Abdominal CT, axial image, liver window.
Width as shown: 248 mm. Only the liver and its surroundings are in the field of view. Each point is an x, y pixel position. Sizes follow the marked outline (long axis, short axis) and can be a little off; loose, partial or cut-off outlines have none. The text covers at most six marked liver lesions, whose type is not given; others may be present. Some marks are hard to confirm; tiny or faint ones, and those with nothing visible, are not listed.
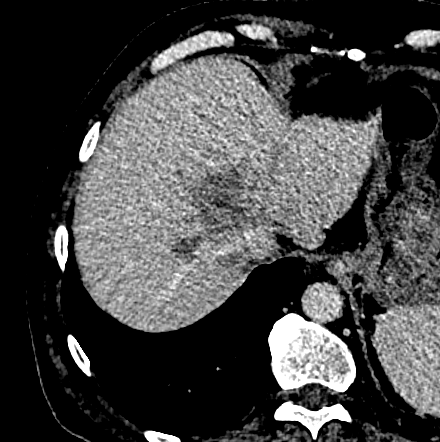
- Findings: This slice shows at least two marked areas that join into one lesion outside it. (1a) Hypoattenuating part in the liver, 66 by 39 mm overall, at (221, 199). (1b) Hypoattenuating part, in the liver, at (234, 262).
- Appearance: Part 1a measures about 60 HU against about 95 HU in the liver around it. It may consist of adjoining lesions.